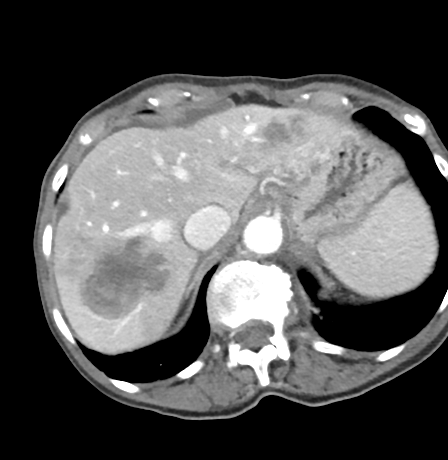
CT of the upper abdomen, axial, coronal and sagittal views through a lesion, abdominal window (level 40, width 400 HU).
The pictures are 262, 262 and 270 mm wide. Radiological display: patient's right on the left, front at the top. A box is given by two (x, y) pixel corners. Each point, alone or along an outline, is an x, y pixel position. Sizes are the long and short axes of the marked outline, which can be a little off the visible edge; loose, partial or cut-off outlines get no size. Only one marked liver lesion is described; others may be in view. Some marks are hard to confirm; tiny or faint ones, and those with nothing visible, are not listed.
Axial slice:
An ovoid hypoattenuating lesion is seen in the right hepatic lobe; it measures about 5.5 x 4.1 cm on this slice. Its attenuation is about 60 HU; the adjacent liver is about 135 HU. Its attenuation is heterogeneous, from about 30 to 95 HU. It lies within (81, 237)-(170, 317).
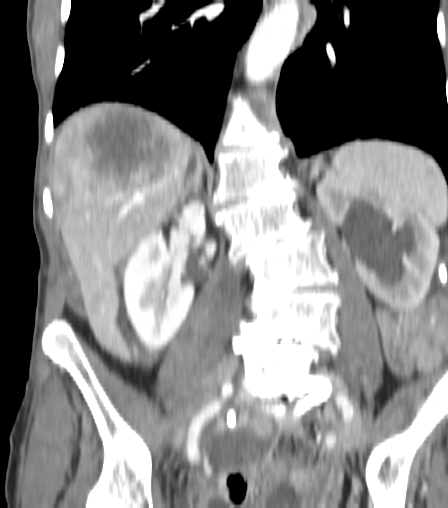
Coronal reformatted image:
5.3 x 4.8 cm. It lies within (82, 107)-(171, 187).
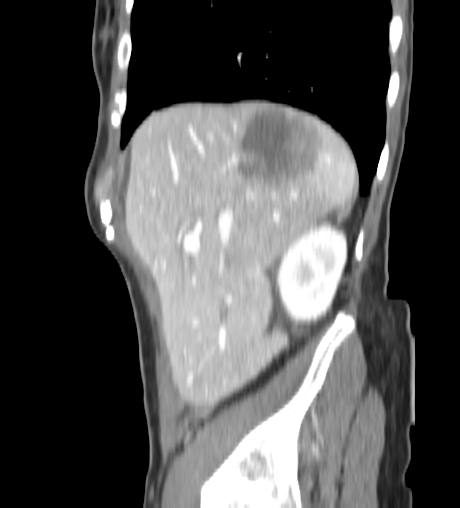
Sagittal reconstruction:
5.2 x 4.7 cm. It lies within (238, 107)-(317, 187).
Conclusion: The lesion is 5.4 x 4.8 x 5.0 cm in extent (transverse x anteroposterior x craniocaudal), about 56 mL.